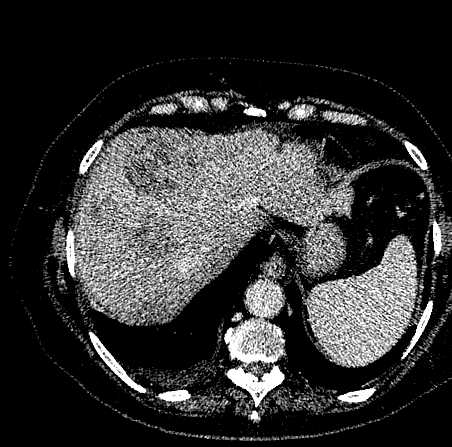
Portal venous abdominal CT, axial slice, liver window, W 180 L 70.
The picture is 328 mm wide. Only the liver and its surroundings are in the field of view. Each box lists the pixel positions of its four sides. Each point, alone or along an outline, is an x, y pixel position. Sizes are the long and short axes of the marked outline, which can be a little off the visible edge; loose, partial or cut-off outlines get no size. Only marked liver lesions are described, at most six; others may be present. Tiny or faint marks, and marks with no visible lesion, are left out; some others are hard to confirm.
Five focal liver lesions are marked on this slice. (1) Hypoattenuating lesion, 58 x 49 mm, in the liver, outline (155, 132) (168, 135) (185, 136) (198, 147) (204, 156) (204, 161) (199, 167) (193, 172) (182, 176) (178, 180) (177, 189) (175, 193) (170, 197) (160, 197) (151, 193) (139, 191) (130, 182) (127, 176) (129, 157) (126, 149) (128, 144) (135, 140) (137, 136). (2) 38 x 32 mm hypoattenuating mass mostly in the right hepatic lobe, outline (152, 214) (164, 216) (171, 222) (171, 232) (174, 247) (162, 258) (136, 255) (128, 248) (124, 236) (124, 231) (126, 229) (137, 227) (145, 216). (3) Mildly hypoattenuating lesion, in the right lobe, at (104, 213). (4) Ovoid hypoattenuating focal lesion, 26 x 15 mm, in the right lobe, posteriorly, subcapsular, outline (150, 300) (156, 301) (164, 307) (166, 310) (166, 315) (161, 319) (152, 321) (136, 321) (132, 319) (131, 313) (142, 303). (5) Hypoattenuating lesion, in the left liver lobe, at (279, 148). Lesion 1's attenuation is about 65 HU; the adjacent liver is about 85 HU.